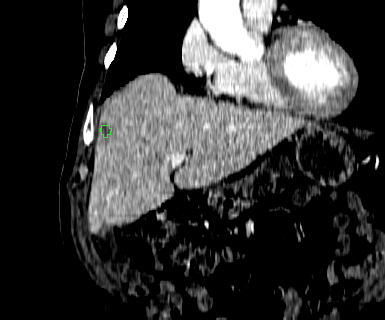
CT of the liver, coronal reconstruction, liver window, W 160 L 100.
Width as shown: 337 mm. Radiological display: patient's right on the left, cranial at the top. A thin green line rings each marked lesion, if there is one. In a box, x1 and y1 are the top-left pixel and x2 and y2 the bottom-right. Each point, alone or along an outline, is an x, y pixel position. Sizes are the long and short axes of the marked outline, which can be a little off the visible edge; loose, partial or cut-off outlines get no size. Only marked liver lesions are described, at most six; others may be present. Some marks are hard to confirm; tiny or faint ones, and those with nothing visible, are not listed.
Findings: This plane shows a hypoattenuating lesion in the right liver lobe, about 10 by 8 mm. It measures about 65 HU against about 110 HU in the liver around it.
Summary: Hypoattenuating lesion, 1.0 cm, in the right liver lobe.